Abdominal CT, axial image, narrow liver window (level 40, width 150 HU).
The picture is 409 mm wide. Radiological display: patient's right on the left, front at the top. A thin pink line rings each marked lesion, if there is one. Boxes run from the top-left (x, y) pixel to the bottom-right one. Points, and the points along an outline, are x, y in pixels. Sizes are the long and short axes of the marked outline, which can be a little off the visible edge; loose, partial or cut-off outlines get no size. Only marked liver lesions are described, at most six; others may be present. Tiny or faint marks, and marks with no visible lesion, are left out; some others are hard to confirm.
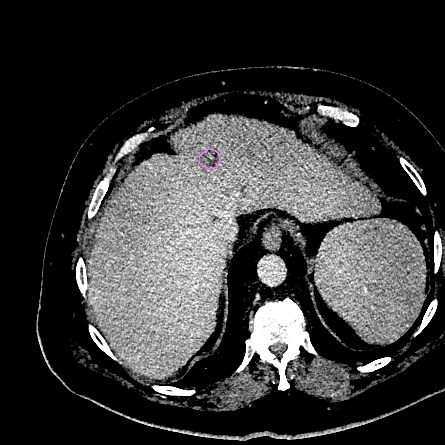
There is a rounded lesion in the liver, measuring about 18 by 17 mm.